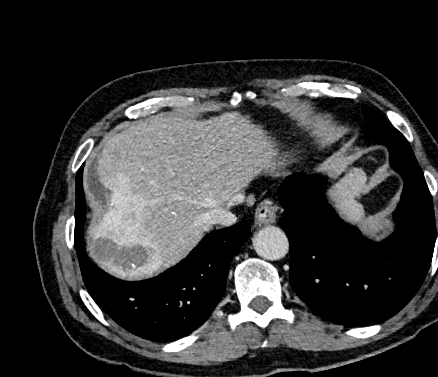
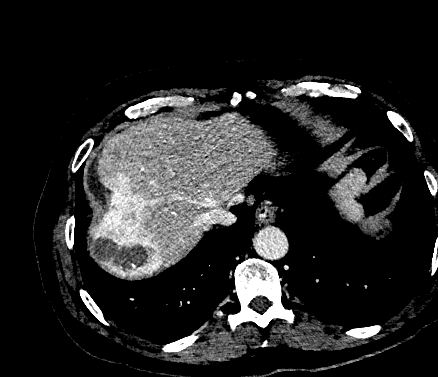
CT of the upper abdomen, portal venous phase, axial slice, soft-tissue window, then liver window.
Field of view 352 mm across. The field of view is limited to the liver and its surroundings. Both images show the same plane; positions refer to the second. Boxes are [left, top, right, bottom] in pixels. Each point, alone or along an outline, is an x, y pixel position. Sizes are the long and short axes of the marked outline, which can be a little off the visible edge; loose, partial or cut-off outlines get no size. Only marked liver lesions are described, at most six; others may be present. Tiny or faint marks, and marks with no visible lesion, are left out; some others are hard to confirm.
This slice shows a poorly enhancing, hypoattenuating mass lesion in the right lobe, toward the back, about 4.8 x 2.0 cm. Its attenuation is about 60 HU; the adjacent liver is about 125 HU. It is well defined. Location on the image: [92, 237, 150, 269].